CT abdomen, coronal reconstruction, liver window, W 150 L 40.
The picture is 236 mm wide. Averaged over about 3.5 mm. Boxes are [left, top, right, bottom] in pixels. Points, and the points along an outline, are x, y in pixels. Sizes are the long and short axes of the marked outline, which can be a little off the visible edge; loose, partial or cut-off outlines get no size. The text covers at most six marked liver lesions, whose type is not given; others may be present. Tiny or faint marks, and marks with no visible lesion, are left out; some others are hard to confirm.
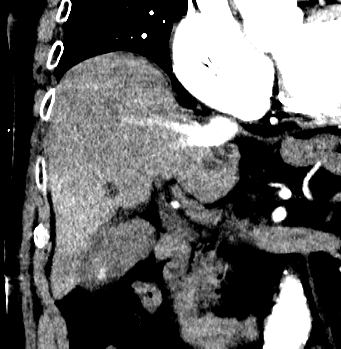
Two marked liver lesions are seen on this plane. (1) Hypoattenuating lesion, in the liver, at (216, 163). (2) Oval hypoattenuating lesion, 12 by 8 mm, in the right hepatic lobe, within [105, 182, 117, 197]. Lesion 1 is hypoattenuating to the liver parenchyma by about 30 HU (20 versus 50 HU).